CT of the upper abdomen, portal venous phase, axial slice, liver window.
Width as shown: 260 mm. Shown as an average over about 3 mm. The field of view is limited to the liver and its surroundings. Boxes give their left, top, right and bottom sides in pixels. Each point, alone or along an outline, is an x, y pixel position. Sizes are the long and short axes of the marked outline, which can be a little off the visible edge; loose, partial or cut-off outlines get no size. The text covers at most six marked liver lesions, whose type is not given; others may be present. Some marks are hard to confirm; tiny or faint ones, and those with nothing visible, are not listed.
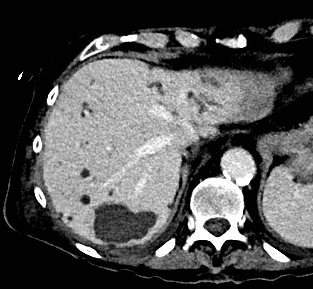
Findings: This slice shows at least six marked liver lesions. (1) Hypoattenuating lesion, 5.3 x 3.3 cm, in the right hepatic lobe, posteriorly, outline (104, 204) (121, 204) (133, 213) (138, 213) (143, 211) (151, 212) (156, 216) (156, 218) (146, 234) (140, 238) (132, 238) (126, 242) (107, 242) (102, 240) (96, 235) (94, 227) (96, 211) (100, 206). (2) Hypoattenuating focal lesion, 0.8 cm, in the right hepatic lobe, toward the back, outline (84, 195) (86, 195) (89, 198) (89, 201) (86, 204) (81, 202) (81, 197). (3) 0.8 cm hypoattenuating lesion in the right liver lobe, outline (84, 169) (88, 171) (88, 175) (85, 177) (81, 175) (81, 172). (4) Hypoattenuating lesion, in the left lobe, at (205, 79). This slice passes near its upper end. (5) 0.5 cm hypoattenuating lesion in the right lobe, toward the back, outline (110, 190) (112, 190) (112, 194) (110, 195) (108, 193). (6) Hypoattenuating lesion, 0.5 cm, in the right lobe, toward the back, within left=67, top=216, right=72, bottom=220. Lesions 3, 5 and 6 are too small to characterize. Lesion 1 is hypoattenuating to the liver parenchyma by about 75 HU (25 versus 100 HU). It is well circumscribed.
Summary: Multiple liver lesions in both lobes, up to 5.3 cm here. All are hypoattenuating to the liver.